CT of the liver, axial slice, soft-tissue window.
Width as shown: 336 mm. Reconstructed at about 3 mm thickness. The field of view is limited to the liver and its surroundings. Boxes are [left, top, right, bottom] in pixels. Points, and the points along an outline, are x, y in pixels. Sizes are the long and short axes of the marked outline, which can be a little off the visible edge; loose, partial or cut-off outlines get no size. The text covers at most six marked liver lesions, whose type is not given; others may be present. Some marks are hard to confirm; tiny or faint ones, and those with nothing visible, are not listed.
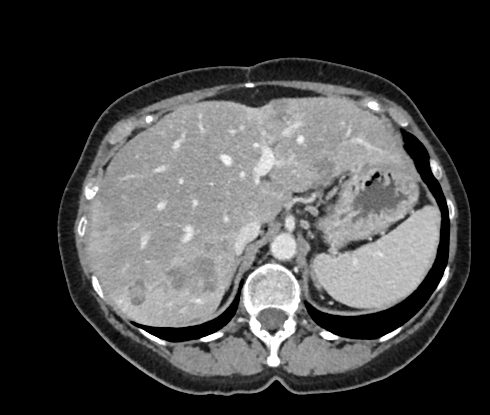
Four focal liver lesions are marked on this slice. (1) Hypoattenuating lesion, 5.0 x 2.8 cm overall, mostly in the right hepatic lobe, outline 221,240 226,240 228,242 228,248 226,250 220,251 213,250 208,253 214,262 217,276 217,284 214,290 193,292 188,289 176,289 168,282 166,271 169,267 181,263 199,253 201,251 200,246 203,243 216,243. (2) Hypoattenuating lesion, in the left lobe, abutting the liver capsule, at (279, 115). (3) 1.7 x 1.0 cm hypoattenuating lesion in the right hepatic lobe, posteriorly, outline 137,281 141,281 144,285 144,299 138,305 131,302 132,288. (4) 1.4 x 1.2 cm hypoattenuating lesion in the left liver lobe, outline 323,158 326,158 333,163 333,170 330,174 319,174 316,171 315,163. Lesion 1 measures about 75 HU against about 105 HU in the liver around it. It may consist of adjoining lesions.